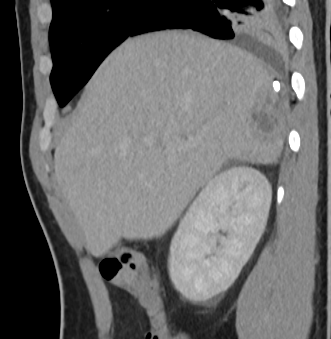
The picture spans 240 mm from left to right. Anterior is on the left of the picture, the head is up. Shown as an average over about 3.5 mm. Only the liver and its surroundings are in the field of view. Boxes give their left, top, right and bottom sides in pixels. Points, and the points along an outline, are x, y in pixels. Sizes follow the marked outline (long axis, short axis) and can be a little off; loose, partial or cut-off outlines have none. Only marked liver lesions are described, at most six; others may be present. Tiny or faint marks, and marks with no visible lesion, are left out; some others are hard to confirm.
Abdominal CT, sagittal reformatted image, soft-tissue window.
There is a hypoattenuating focal lesion in the right hepatic lobe, toward the back. Its attenuation is about 50 HU; the adjacent liver is about 80 HU. Position: (265, 115).